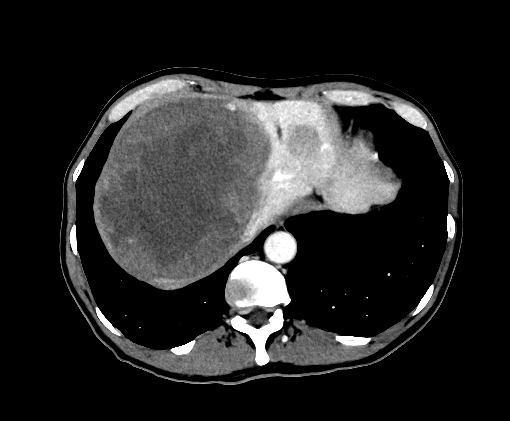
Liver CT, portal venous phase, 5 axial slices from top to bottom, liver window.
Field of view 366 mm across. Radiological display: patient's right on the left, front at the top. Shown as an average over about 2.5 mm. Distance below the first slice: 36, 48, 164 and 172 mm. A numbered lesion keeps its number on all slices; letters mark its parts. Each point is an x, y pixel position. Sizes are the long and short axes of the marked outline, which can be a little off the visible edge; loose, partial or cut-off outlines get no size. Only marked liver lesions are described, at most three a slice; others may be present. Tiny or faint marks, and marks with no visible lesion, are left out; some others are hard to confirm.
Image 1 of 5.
At least two marked liver lesions are seen on this slice. (1) Large poorly enhancing, hypoattenuating mass lesion in the liver, subcapsular, at (183, 184). (2) Round hypoattenuating focal lesion, 28 x 25 mm, in the left liver lobe, at (304, 142). Lesion 1's attenuation is about 45 HU; the adjacent liver is about 100 HU.
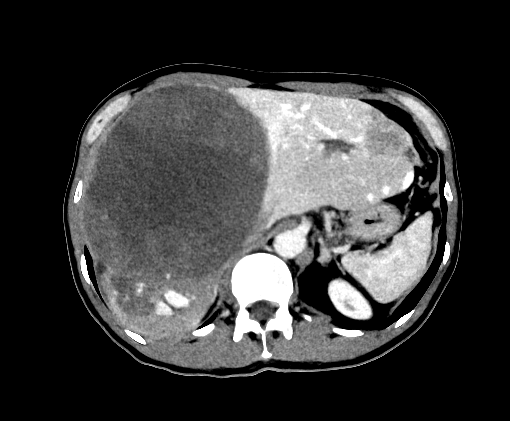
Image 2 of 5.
This slice shows three marked liver lesions. (1) 170 x 128 mm ovoid poorly enhancing, hypoattenuating mass lesion in the liver, at (177, 189). (3) 39 x 27 mm hypoattenuating lesion in the left lobe, at (382, 137). (4) Hypoattenuating, poorly enhancing lesion, in the left liver lobe, at (334, 145). Lesion 1 is hypoattenuating to the liver parenchyma by about 45 HU (40 versus 85 HU).
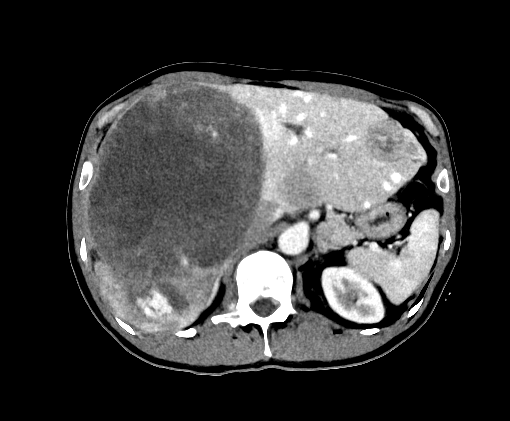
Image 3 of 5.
At least three marked liver lesions are seen on this slice. (1) Oval poorly enhancing, hypoattenuating lesion, 173 x 132 mm, in the liver, at (178, 185). (3) Oval hypoattenuating mass lesion, 40 x 29 mm, in the left liver lobe, at (380, 140). (5) 29 x 27 mm round hypoattenuating focal lesion mainly in the left lobe, at (298, 188). Lesion 1's attenuation is about 40 HU; the adjacent liver is about 85 HU.
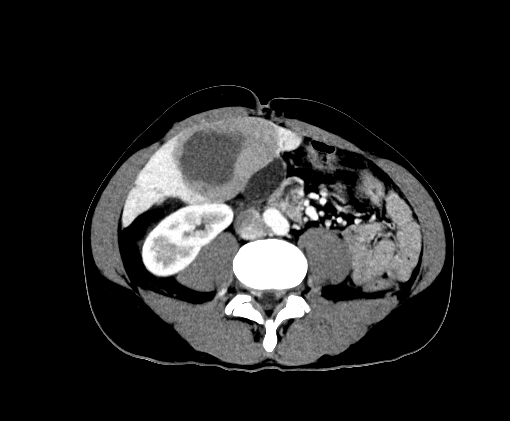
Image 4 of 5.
(6) A large poorly enhancing, hypoattenuating lesion is seen in the liver. It measures about 50 HU against about 85 HU in the liver around it. It lies at (208, 158).
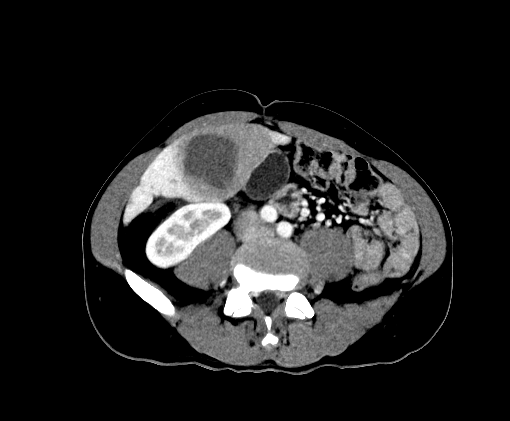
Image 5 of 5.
(6) A large poorly enhancing, hypoattenuating mass is seen in the liver. It measures about 50 HU against about 85 HU in the liver around it. Location on the image: (210, 162).
Conclusion: Six marked liver lesions are seen on these slices in both lobes.